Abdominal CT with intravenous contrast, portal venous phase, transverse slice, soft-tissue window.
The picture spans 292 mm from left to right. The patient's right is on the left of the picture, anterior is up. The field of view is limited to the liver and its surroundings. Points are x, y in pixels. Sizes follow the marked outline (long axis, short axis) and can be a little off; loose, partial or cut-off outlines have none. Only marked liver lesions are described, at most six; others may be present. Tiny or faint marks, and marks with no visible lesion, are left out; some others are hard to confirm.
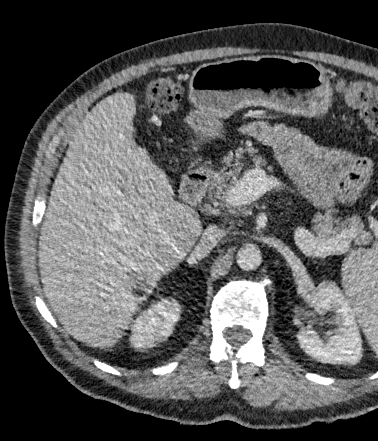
On this image: There is a hypoattenuating focal lesion in the right lobe, posteriorly. It measures about 50 HU against about 105 HU in the liver around it. It is heterogeneous, ranging from about -50 to 90 HU. Location on the image: (140, 284).
Conclusion: Hypoattenuating focal lesion in the right lobe.